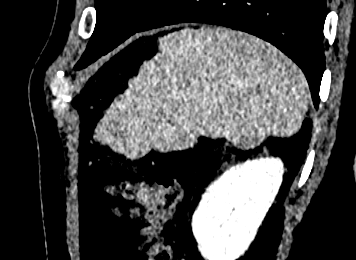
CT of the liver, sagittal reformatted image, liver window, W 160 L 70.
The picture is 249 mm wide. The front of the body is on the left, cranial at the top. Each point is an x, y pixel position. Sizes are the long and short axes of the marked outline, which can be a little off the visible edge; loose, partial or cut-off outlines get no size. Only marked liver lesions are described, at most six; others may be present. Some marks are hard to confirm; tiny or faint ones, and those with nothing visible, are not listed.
{"findings": "Hypoattenuating lesion in the right hepatic lobe, posteriorly.", "appearance": "Its attenuation is about 75 HU; the adjacent liver is about 95 HU.", "position": "(250, 137).", "impression": "Hypoattenuating lesion in the right hepatic lobe."}